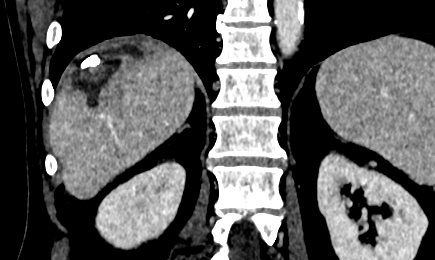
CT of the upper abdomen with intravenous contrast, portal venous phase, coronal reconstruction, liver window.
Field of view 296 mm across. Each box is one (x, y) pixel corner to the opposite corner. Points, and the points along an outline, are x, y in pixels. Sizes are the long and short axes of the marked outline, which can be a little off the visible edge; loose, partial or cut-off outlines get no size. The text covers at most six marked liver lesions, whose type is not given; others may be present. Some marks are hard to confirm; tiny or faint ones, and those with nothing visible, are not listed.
Description: Hypoattenuating mass lesion in the right liver lobe. It measures about 40 HU against about 100 HU in the liver around it. It is heterogeneous, ranging from about 15 to 80 HU. It could be a cluster of lesions or two adjacent lesions that have merged. It contains markedly hyperattenuating material (over 1000 HU) at (98, 58). It lies at (92, 83).
IMPRESSION: Hypoattenuating mass lesion in the right liver lobe on this plane.